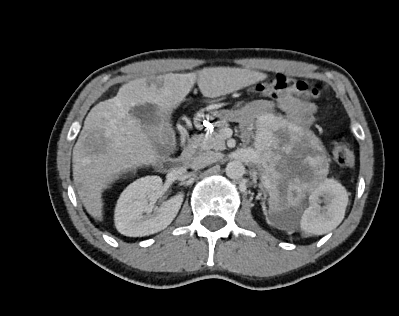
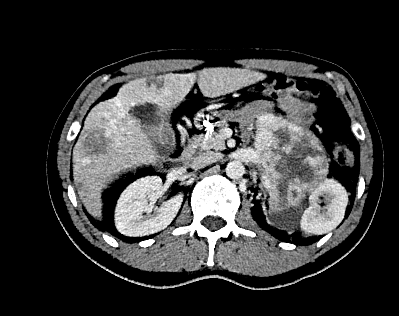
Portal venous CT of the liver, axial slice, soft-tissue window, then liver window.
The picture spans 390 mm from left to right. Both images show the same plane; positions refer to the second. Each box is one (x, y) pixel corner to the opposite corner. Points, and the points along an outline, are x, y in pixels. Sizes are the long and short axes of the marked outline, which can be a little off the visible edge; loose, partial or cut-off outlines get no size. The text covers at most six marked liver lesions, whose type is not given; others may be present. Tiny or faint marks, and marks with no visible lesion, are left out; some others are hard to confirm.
{"findings": "Two focal liver lesions are marked on this slice. (1) Hypoattenuating lesion, 33 by 27 mm, in the right lobe, within (79, 128) to (111, 155). (2) Hypoattenuating, poorly enhancing lesion, 17 by 12 mm, in the liver, within (147, 77) to (163, 88).", "appearance": "Lesion 1 is hypoattenuating to the liver parenchyma by about 30 HU (60 versus 90 HU).", "impression": "Multiple liver lesions, up to 3.3 cm here."}